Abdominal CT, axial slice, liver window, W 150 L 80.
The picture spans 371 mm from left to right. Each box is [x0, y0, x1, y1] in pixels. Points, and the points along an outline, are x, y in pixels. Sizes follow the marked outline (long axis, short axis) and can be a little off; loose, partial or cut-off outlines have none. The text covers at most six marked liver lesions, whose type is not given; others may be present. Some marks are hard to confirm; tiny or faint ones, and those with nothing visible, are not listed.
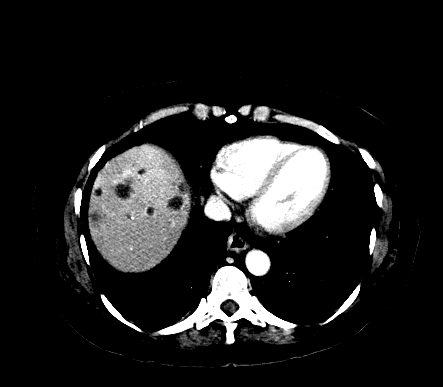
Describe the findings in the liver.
This slice shows seven marked liver lesions. (1) 1.5 x 1.4 cm hypoattenuating lesion in the right liver lobe, outline 126,181 129,181 131,191 127,197 121,197 116,193 115,187 118,184 122,184. (2) 1.3 x 1.1 cm hypoattenuating lesion in the liver, outline 176,196 182,199 182,204 178,209 173,209 169,207 168,203 172,198. (3) Hypoattenuating lesion in the right lobe, at (95, 216). It is larger on the slices below. (4) Hypoattenuating lesion, 0.8 cm, in the liver, outline 180,184 184,184 186,186 187,188 186,191 184,192 180,191 179,189. (5) Hypoattenuating lesion, 0.7 cm, in the right lobe, within [94, 189, 101, 195]. (6) Hypoattenuating lesion, 0.6 cm, in the right liver lobe, outline 148,208 152,208 153,211 151,214 147,212. At this size, lesions 5 and 6 are too small to characterize.
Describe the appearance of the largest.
Lesion 1 measures about 20 HU against about 105 HU in the liver around it. It is well circumscribed.